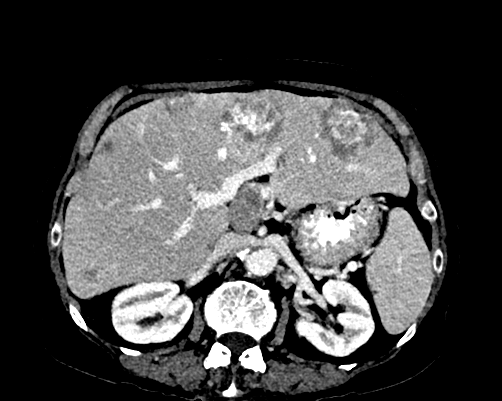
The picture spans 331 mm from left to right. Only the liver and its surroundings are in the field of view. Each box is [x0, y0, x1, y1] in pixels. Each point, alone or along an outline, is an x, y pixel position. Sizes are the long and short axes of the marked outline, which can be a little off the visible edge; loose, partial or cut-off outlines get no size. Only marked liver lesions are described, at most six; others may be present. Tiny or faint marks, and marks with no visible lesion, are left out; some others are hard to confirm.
Portal venous liver CT, transverse slice, liver window.
Findings: This slice shows at least four marked liver lesions. (1) Mass with heterogeneous contrast enhancement, 4.0 x 3.3 cm, in the left lobe, within [322, 102, 375, 161]. (2) Lesion with heterogeneous enhancement, 4.0 x 3.1 cm, in the left lobe, within [222, 96, 280, 143]. (3) Rounded hypoattenuating focal lesion in the right lobe, at (107, 147). This slice passes near its lower end. (4) Hypoattenuating focal lesion, 0.8 cm, in the right liver lobe, within [84, 270, 95, 280]. Lesion 4 is too small to characterize. Lesion 1 ranges from about 80 to 160 HU.
Impression: Multiple liver lesions in both lobes, up to 4.0 cm here.